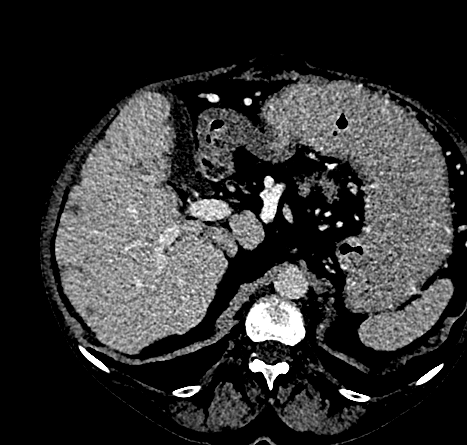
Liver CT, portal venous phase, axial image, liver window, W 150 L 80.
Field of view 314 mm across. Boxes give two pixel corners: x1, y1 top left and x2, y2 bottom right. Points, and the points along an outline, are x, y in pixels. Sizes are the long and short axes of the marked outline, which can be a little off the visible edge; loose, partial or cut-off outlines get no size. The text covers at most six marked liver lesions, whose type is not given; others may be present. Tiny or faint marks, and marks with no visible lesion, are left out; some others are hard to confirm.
{"findings": "A hypoattenuating focal lesion is seen in the right hepatic lobe, posteriorly; it measures about 3 mm on this slice. At this size it is too small to characterize.", "position": "Its bounding box is x1=87 y1=309 x2=91 y2=312.", "impression": "Hypoattenuating focal lesion in the right hepatic lobe, up to 3 mm here."}